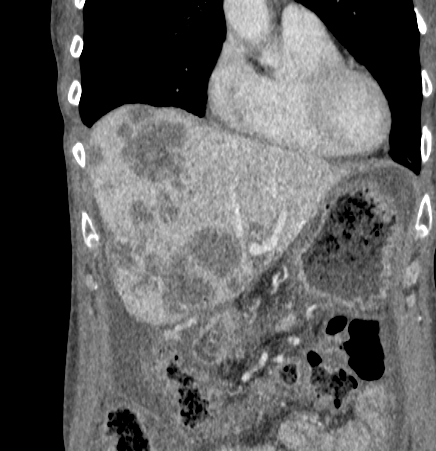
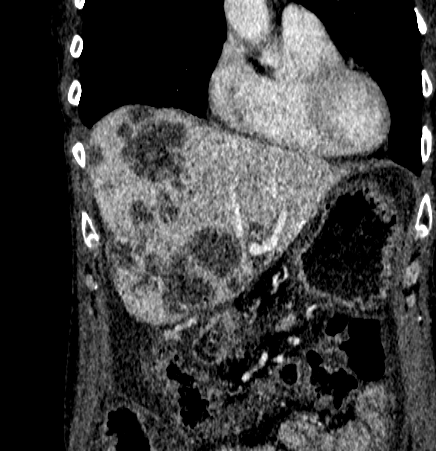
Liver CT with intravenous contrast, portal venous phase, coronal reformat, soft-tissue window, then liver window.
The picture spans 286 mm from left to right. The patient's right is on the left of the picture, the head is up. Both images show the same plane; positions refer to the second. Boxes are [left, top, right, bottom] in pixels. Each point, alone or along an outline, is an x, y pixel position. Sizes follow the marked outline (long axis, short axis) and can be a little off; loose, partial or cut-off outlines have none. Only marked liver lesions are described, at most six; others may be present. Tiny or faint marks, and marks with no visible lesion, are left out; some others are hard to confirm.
This plane shows four marked areas, which belong to three liver lesions. (1a) Large hypoattenuating part in the liver, at (193, 277). (1b) Large hypoattenuating part, in the liver, at (153, 147). (2) 1.2 x 1.0 cm rounded hypoattenuating, poorly enhancing lesion in the right liver lobe, within [88, 146, 102, 162]. (3) Round poorly enhancing, hypoattenuating lesion, 1.0 x 1.0 cm, in the left hepatic lobe, within [248, 222, 262, 237]. Part 1a is hypoattenuating to the liver parenchyma by about 50 HU (60 versus 110 HU). It enhances only in part, measuring from about 30 to 105 HU. It may consist of adjoining lesions.